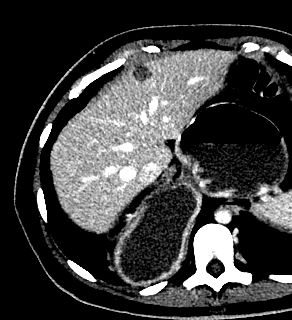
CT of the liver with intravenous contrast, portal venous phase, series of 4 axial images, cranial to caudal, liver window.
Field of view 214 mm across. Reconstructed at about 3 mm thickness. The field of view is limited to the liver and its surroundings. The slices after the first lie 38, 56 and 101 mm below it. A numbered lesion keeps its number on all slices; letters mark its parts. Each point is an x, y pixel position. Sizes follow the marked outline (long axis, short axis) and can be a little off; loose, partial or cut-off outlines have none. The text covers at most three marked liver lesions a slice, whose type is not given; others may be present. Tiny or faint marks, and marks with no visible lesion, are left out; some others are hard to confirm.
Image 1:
(1) This slice shows a round hypoattenuating, poorly enhancing lesion in the liver, about 14 by 12 mm. It measures about 55 HU against about 110 HU in the liver around it. Location on the image: (141, 73).
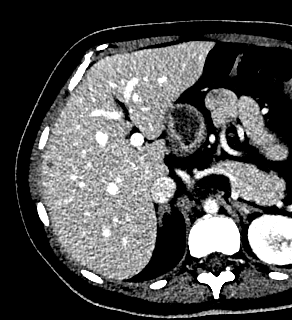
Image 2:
(2) There is a hypoattenuating focal lesion in the right lobe, measuring about 5 mm. At this size it is too small to characterize. Position: (49, 164).
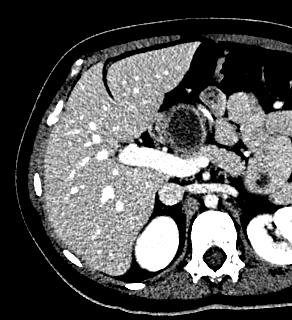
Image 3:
No liver lesion is outlined on this slice. The liver measures about 115 HU.
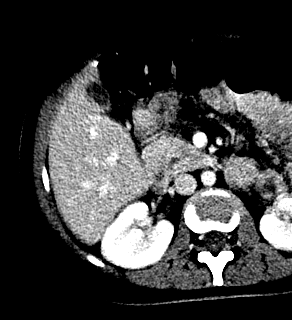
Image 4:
No liver lesion is outlined on this slice. The liver measures about 115 HU.
Summary: Two liver lesions are marked in the scan. The largest is 1.4 x 1.2 x 1.3 cm in extent (transverse x anteroposterior x craniocaudal), about 1.1 mL.